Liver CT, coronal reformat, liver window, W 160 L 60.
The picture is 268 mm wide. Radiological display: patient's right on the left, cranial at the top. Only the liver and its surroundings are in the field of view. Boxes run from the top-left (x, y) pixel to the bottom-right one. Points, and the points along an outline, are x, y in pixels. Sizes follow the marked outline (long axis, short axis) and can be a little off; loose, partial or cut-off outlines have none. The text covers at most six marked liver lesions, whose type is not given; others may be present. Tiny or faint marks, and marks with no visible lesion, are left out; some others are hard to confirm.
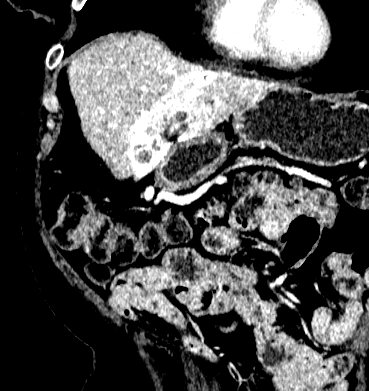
On this image: Two marked liver lesions are seen on this plane. (1) Lesion, in the liver, at (147, 151). (2) Slightly hypoattenuating focal lesion in the liver, at (178, 127).
Conclusion: Two liver lesions on this plane.